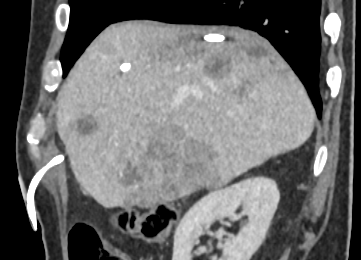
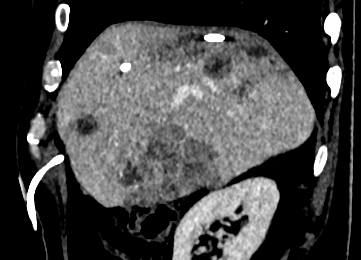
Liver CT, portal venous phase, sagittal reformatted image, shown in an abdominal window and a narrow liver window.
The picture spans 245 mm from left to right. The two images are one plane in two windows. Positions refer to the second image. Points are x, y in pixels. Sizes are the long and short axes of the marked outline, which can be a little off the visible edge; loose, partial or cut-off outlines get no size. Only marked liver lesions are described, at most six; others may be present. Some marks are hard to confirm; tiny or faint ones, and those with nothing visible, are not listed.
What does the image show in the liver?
This plane shows four marked areas, which belong to three liver lesions. (1) Hypoattenuating lesion, 7.1 x 5.8 cm, in the right lobe, subcapsular, at (165, 163). (2a) Large hypoattenuating part, in the right lobe, subcapsular, at (190, 44). (3) Round hypoattenuating, poorly enhancing focal lesion, 1.8 x 1.7 cm, in the liver, at (86, 125). (2b) Hypoattenuating part, in the right hepatic lobe, posteriorly, at (243, 89).
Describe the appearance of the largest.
Lesion 1 is hypoattenuating to the liver parenchyma by about 30 HU (80 versus 110 HU). It shows heterogeneous contrast enhancement, from about 50 to 110 HU.